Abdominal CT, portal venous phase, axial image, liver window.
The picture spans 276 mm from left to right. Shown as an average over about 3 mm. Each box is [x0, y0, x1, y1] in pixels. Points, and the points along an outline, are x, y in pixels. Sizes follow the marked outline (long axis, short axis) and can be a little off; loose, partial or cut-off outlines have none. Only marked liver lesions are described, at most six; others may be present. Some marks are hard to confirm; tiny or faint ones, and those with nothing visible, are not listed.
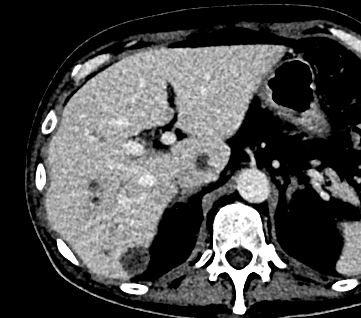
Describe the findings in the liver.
This slice shows at least four marked liver lesions. (1) 24 by 22 mm poorly enhancing, hypoattenuating lesion in the right lobe, toward the back, within [120, 246, 149, 274]. (2) Hypoattenuating, poorly enhancing lesion, 14 by 13 mm, in the liver, within [194, 153, 209, 171]. (3) Hypoattenuating lesion in the right lobe, at (94, 185). This slice passes near its lower end. (4) Hypoattenuating lesion, 5 mm, in the right lobe, within [93, 197, 98, 202]. At this size, lesion 4 is too small to characterize.
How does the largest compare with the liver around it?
Lesion 1's attenuation is about 40 HU; the adjacent liver is about 105 HU.